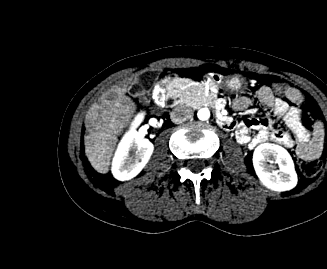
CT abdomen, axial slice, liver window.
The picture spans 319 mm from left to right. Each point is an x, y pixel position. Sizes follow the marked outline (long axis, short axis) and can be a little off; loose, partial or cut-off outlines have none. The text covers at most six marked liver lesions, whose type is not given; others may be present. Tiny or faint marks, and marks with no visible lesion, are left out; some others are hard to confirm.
Description: This slice shows a hypoattenuating lesion in the right lobe, toward the front. It is larger on the slices above. It is hypoattenuating to the liver parenchyma by about 30 HU (65 versus 95 HU). Position: (110, 97).
IMPRESSION: Hypoattenuating lesion in the right lobe on this slice.